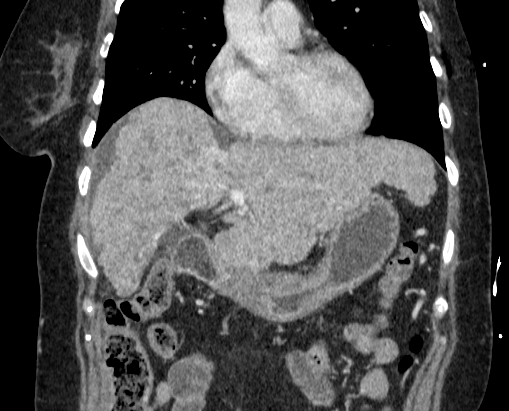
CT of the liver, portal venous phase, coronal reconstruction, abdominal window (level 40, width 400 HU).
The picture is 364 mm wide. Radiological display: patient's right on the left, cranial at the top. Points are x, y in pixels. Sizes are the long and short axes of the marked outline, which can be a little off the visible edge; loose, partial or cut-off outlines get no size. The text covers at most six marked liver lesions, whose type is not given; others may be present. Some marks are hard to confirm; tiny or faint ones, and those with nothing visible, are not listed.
A hypoattenuating lesion is seen in the right lobe. It is hypoattenuating to the liver parenchyma by about 30 HU (65 versus 95 HU). It lies at (145, 173).